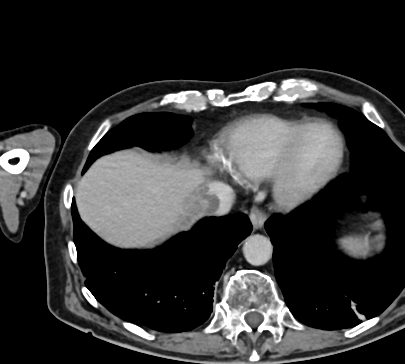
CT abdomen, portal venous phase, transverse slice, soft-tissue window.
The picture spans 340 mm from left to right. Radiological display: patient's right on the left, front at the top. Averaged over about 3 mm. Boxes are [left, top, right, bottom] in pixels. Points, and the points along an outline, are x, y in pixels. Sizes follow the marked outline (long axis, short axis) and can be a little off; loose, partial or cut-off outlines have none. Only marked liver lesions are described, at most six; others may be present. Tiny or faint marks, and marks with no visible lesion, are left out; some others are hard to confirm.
FINDINGS: A hypoattenuating lesion is seen in the liver, abutting the liver capsule. This slice passes near its upper end. It is hypoattenuating to the liver parenchyma by about 35 HU (65 versus 100 HU). It may consist of adjoining lesions. Location on the image: (193, 205).
Summary: Hypoattenuating lesion in the liver.